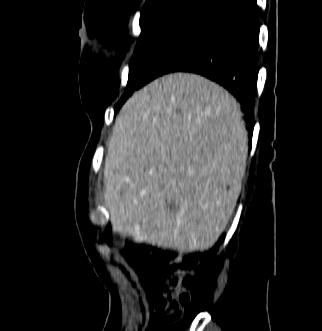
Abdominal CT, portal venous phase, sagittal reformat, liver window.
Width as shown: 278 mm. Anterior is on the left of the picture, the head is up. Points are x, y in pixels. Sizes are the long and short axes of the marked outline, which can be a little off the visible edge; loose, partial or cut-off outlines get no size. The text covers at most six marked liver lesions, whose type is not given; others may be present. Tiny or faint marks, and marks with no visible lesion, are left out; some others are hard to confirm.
- Findings: At least two marked liver lesions are seen on this plane. (1) 12 x 10 mm hypoattenuating lesion in the right lobe, at (171, 206). (2) 4 mm hypoattenuating focal lesion in the right hepatic lobe, posteriorly, at (227, 188). Lesion 2 is too small to characterize.
- Appearance: Lesion 1's attenuation is about 80 HU; the adjacent liver is about 110 HU.
- Impression: Multiple liver lesions in the right lobe, up to 1.2 cm here.